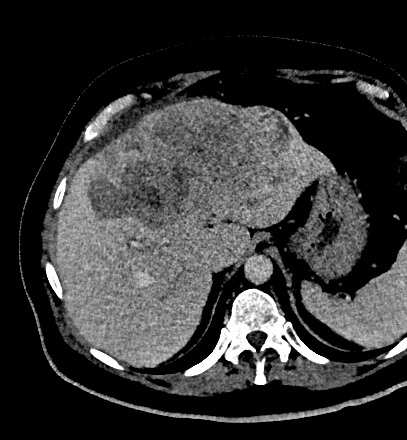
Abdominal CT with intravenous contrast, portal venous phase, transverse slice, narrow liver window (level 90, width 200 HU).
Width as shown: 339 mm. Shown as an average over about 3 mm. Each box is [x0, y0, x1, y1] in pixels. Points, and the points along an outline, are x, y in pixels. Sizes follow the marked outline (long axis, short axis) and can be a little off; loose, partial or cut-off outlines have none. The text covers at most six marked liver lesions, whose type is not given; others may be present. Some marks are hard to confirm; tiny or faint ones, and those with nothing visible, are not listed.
Two marked liver lesions are seen on this slice. (1) Hypoattenuating mass lesion, 178 x 84 mm, in the liver, within [87, 103, 292, 228]. (2) Hypoattenuating focal lesion, 7 mm, in the left lobe, within [246, 200, 254, 206]. At this size, lesion 2 is too small to characterize. Lesion 1's attenuation is about 70 HU; the adjacent liver is about 95 HU.